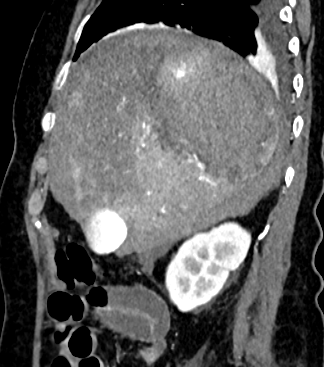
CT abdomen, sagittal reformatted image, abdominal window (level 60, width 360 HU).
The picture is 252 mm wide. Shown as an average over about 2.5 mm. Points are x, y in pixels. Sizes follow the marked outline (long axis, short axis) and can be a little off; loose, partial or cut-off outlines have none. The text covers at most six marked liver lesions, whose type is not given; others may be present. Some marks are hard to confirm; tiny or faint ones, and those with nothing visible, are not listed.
- Findings: Two marked liver lesions are seen on this plane. (1) Large heterogeneous mass, in the right hepatic lobe, at (207, 110). (2) Large lesion, in the liver, at (107, 166).
- Appearance: Lesion 1 is heterogeneous, ranging from about 40 to 115 HU.
- Impression: Two liver lesions on this plane.